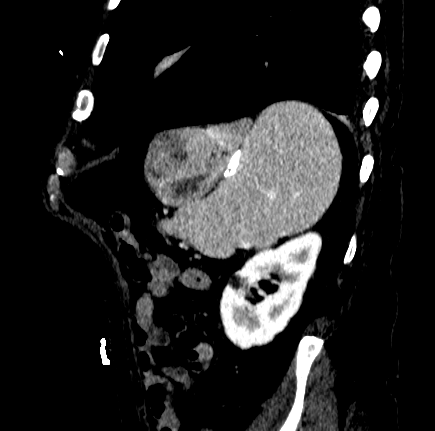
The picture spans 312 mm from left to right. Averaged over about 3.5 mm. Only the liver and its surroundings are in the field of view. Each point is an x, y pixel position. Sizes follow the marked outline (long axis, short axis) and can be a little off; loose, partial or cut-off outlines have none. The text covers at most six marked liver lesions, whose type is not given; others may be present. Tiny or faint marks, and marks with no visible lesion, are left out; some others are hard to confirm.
Portal venous liver CT, sagittal reformat, liver window, W 180 L 100.
On this image: A hypoattenuating mass lesion is seen in the left hepatic lobe; it measures about 59 by 53 mm on this plane. It measures about 95 HU against about 120 HU in the liver around it. It shows heterogeneous contrast enhancement, from about 55 to 120 HU.
Conclusion: Hypoattenuating mass lesion in the left hepatic lobe, up to 5.9 cm here.